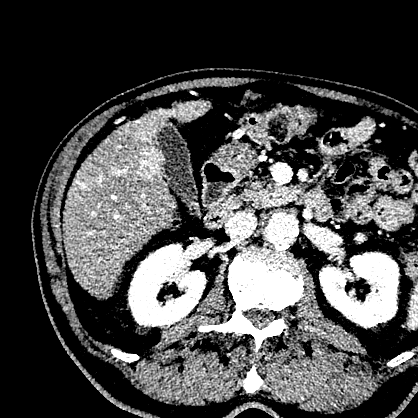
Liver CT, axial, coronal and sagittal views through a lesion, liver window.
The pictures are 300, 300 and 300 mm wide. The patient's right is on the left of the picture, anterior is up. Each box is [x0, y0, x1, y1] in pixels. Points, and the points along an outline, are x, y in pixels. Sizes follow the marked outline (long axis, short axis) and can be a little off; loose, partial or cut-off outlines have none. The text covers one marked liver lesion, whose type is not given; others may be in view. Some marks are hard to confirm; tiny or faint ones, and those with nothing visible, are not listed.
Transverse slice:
This slice shows a hyperattenuating focal lesion in the right liver lobe. Its attenuation is about 90 HU; the adjacent liver is about 60 HU. Location on the image: (148, 165).
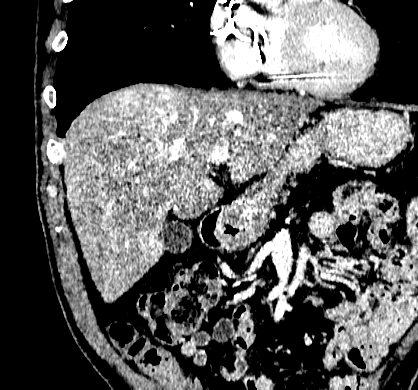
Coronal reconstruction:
Position: (147, 239).
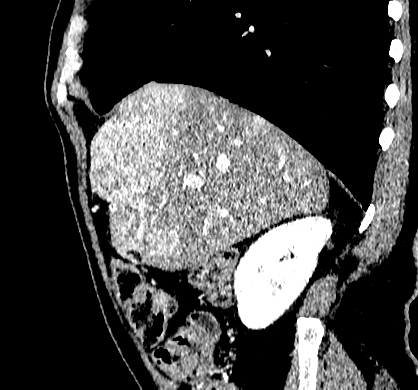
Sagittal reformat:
Position: (169, 238).
IMPRESSION: Hyperattenuating focal lesion in the right liver lobe.